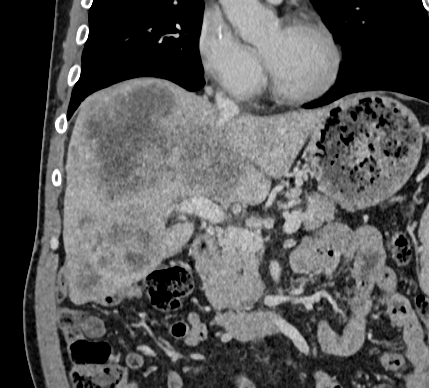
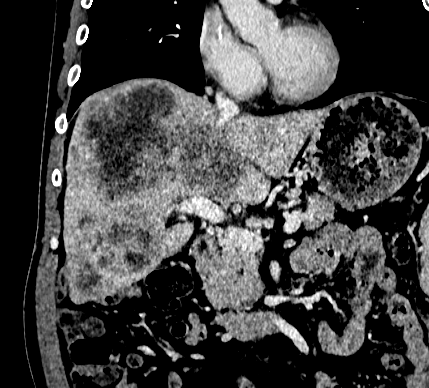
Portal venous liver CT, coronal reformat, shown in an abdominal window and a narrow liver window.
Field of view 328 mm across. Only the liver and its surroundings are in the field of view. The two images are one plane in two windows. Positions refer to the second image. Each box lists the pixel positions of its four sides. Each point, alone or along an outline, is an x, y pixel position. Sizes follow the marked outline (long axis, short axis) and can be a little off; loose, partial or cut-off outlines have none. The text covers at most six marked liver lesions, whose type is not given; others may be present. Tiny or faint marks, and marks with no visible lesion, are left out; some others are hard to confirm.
Description: One marked liver lesion appears as three separate parts on this plane. (1a) Lobulated hypoattenuating part, 132 by 96 mm overall, mostly in the right hepatic lobe, outline (152, 82) (167, 86) (174, 94) (174, 123) (194, 121) (228, 129) (230, 143) (246, 162) (244, 182) (233, 198) (219, 199) (189, 191) (176, 181) (121, 199) (108, 199) (99, 190) (92, 145) (81, 135) (82, 123) (93, 104) (102, 103) (108, 93) (130, 93) (135, 86). (1b) Large lobulated hypoattenuating part in the right lobe, at (128, 246). (1c) 12 by 11 mm rounded hypoattenuating, poorly enhancing part in the right liver lobe, outline (84, 214) (89, 216) (92, 221) (89, 228) (86, 229) (82, 228) (78, 224) (78, 218) (83, 216). Part 1a's attenuation is about 45 HU; the adjacent liver is about 90 HU. It is partially enhancing, ranging from about 10 to 80 HU. It may consist of adjoining lesions.